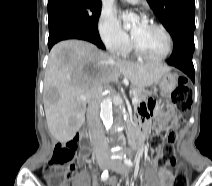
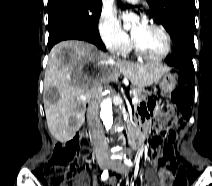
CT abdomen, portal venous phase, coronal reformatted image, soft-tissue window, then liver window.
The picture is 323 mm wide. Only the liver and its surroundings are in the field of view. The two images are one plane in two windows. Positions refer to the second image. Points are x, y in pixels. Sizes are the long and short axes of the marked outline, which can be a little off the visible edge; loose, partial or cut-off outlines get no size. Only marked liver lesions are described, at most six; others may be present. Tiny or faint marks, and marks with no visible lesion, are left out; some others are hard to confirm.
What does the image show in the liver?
This plane shows four marked liver lesions. (1) Large hypoattenuating mass lesion, in the liver, at (85, 70). (2) Round hypoattenuating lesion, 2.8 x 2.5 cm, in the right liver lobe, at (52, 95). (3) Round hypoattenuating lesion, 1.7 x 1.7 cm, in the right lobe, at (73, 121). (4) 1.1 x 1.0 cm rounded slightly hypoattenuating lesion in the right hepatic lobe, at (80, 107).
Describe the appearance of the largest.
Lesion 1 is hypoattenuating to the liver parenchyma by about 25 HU (85 versus 110 HU).